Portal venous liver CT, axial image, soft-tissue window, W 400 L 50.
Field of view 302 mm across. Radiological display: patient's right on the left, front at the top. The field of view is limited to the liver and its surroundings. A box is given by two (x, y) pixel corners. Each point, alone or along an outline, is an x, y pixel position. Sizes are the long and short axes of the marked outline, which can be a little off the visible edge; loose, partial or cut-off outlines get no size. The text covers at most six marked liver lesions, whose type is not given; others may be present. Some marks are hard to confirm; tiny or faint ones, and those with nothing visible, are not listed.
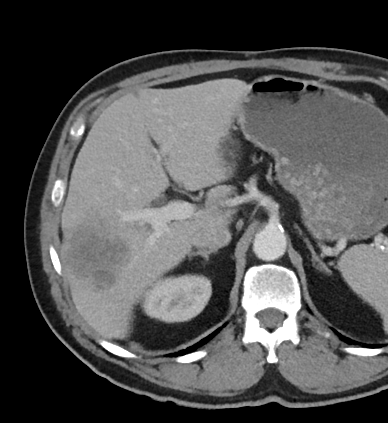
FINDINGS: A poorly enhancing, hypoattenuating lesion is seen in the right liver lobe; it measures about 62 x 52 mm on this slice. It is hypoattenuating to the liver parenchyma by about 40 HU (50 versus 90 HU). Its outline runs through (92, 211) (96, 211) (103, 218) (109, 221) (116, 233) (126, 242) (129, 248) (128, 261) (121, 268) (115, 283) (110, 287) (102, 290) (95, 290) (83, 281) (76, 278) (68, 271) (63, 261) (63, 251) (66, 242) (67, 231) (81, 222) (87, 213).
Conclusion: Poorly enhancing, hypoattenuating lesion in the right liver lobe, up to 6.2 cm here.